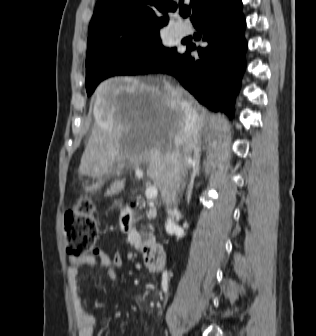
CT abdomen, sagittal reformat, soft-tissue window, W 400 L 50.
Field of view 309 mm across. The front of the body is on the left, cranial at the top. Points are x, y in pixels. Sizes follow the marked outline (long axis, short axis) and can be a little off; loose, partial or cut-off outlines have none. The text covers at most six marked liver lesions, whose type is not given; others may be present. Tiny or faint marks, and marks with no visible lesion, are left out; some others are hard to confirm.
On this image: This plane shows two marked liver lesions. (1) Large hypoattenuating mass lesion, in the liver, at (148, 124). (2) Hypoattenuating focal lesion, 0.6 cm, in the liver, at (184, 96). At this size, lesion 2 is too small to characterize. Lesion 1 measures about 40 HU against about 80 HU in the liver around it. It is heterogeneous, ranging from about 20 to 90 HU.
IMPRESSION: Two liver lesions on this plane.